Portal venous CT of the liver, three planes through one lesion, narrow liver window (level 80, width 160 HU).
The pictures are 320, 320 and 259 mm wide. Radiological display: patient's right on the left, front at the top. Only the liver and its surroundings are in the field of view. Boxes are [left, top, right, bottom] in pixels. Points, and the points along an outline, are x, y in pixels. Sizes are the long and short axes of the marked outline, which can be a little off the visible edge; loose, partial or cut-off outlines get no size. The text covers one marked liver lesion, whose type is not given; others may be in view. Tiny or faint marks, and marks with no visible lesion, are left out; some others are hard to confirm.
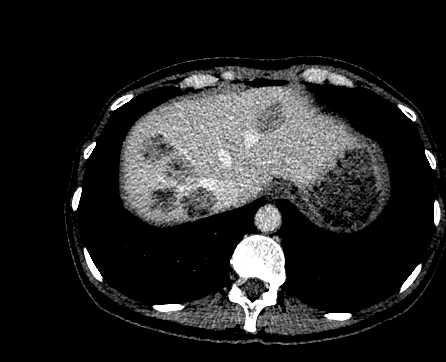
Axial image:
Lobulated poorly enhancing, hypoattenuating mass mainly in the right lobe, about 48 by 20 mm overall. It is hypoattenuating to the liver parenchyma by about 45 HU (55 versus 100 HU). Its outline is notched, as when neighboring lesions touch. Location on the image: [150, 186, 215, 215].
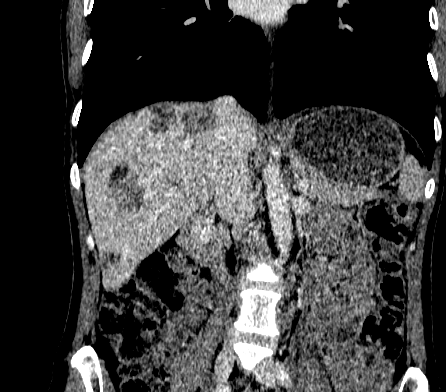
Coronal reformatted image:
48 by 22 mm overall. Position: [150, 102, 215, 133].
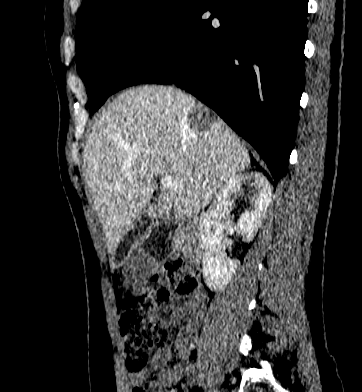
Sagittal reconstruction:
21 by 19 mm. Its bounding box is [188, 105, 215, 133].
IMPRESSION: The lesion spans 49 mm transverse, 22 mm anteroposterior and 23 mm craniocaudal, volume about 10 mL.